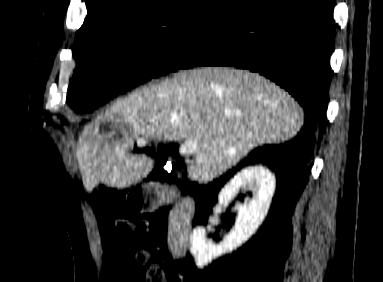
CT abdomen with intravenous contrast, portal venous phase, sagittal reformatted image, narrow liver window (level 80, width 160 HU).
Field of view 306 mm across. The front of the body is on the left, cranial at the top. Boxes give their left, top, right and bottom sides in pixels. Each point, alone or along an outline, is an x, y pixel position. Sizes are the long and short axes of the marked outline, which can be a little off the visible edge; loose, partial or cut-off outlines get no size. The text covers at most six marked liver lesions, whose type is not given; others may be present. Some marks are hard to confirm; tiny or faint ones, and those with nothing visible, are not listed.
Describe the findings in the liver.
Round hypoattenuating lesion in the liver, about 28 x 24 mm.
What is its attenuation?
It is hypoattenuating to the liver parenchyma by about 30 HU (65 versus 95 HU).
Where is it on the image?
It lies within left=99, top=113, right=132, bottom=143.